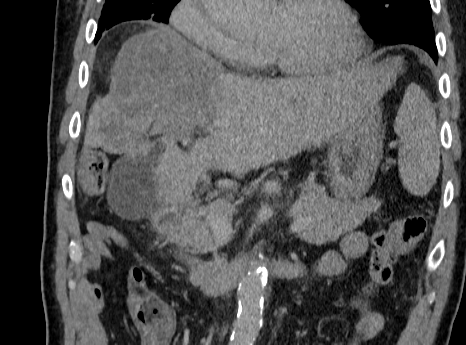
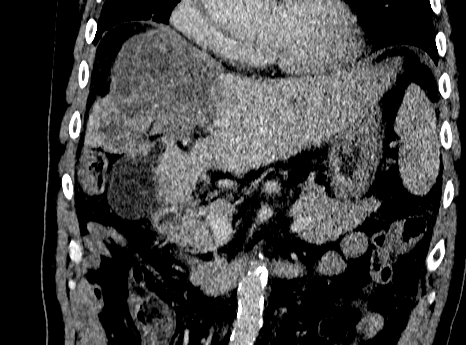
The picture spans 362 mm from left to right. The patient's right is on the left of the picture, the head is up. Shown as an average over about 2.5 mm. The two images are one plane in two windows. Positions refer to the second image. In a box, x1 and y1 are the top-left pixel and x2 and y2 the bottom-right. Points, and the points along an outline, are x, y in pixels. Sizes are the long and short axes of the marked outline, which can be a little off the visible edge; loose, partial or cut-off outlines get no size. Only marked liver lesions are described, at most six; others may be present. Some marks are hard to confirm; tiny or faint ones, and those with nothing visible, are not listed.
CT of the liver, coronal reconstruction, shown in an abdominal window and a narrow liver window.
This plane shows at least two marked liver lesions. (1) Hypoattenuating mass, 10.8 x 8.5 cm, mostly in the right hepatic lobe, outline 156,30 173,33 217,64 220,83 211,116 194,121 186,138 166,137 152,122 147,122 146,150 112,150 105,146 99,126 103,118 114,110 111,95 116,64 129,41. (2) Hypoattenuating lesion, 0.7 cm, in the left liver lobe, outline 294,98 298,100 298,104 296,106 293,106 290,103 290,100. Lesion 1 measures about 45 HU against about 65 HU in the liver around it.